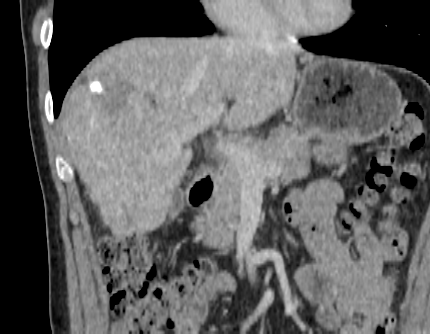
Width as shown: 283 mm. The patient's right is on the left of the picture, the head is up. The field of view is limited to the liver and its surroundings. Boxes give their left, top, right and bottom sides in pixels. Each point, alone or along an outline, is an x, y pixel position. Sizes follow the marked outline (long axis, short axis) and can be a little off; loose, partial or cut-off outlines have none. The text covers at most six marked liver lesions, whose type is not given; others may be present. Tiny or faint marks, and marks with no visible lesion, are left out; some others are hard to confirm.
CT of the upper abdomen with intravenous contrast, portal venous phase, coronal reformatted image, soft-tissue window, W 400 L 50.
Description: Heterogeneous lesion in the right liver lobe. Its attenuation is heterogeneous, from about 50 to 150 HU. A markedly hyperattenuating focus of over 300 HU lies within it at (93, 87). Position: (114, 93).
Summary: Heterogeneous lesion in the right liver lobe on this plane.